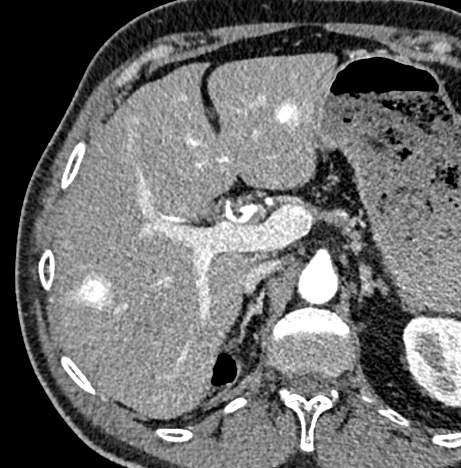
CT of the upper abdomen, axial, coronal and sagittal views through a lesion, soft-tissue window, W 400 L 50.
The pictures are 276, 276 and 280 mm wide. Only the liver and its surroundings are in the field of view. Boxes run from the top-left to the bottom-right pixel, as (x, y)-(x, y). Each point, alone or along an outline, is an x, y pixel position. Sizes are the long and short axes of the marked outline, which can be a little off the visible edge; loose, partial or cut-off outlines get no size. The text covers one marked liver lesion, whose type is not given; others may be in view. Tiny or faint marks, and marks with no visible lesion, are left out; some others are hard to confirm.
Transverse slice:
There is a rounded hyperattenuating lesion in the right lobe, measuring about 17 by 16 mm. It is hyperattenuating to the liver parenchyma by about 155 HU (245 versus 90 HU). Outline: (88, 279) (98, 279) (105, 285) (106, 299) (103, 303) (89, 306) (82, 299) (81, 287).
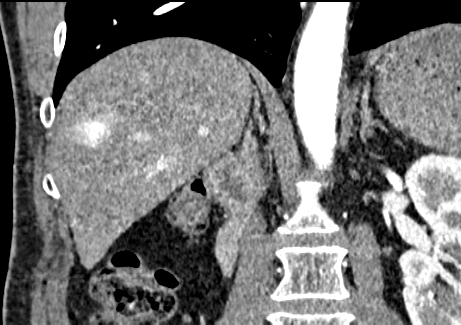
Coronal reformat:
It lies at (94, 128).
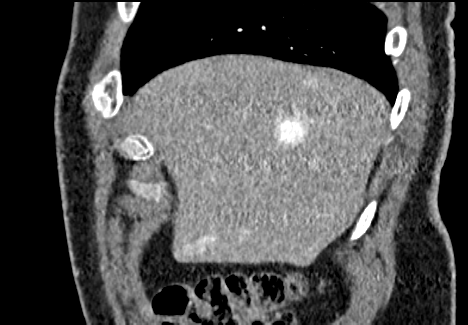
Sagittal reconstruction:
22 by 18 mm. Its edge follows (291, 115) (304, 115) (306, 129) (303, 132) (301, 140) (296, 140) (295, 143) (281, 143) (281, 131) (279, 130) (277, 121) (280, 120) (281, 117) (290, 117).
Summary: Rounded hyperattenuating lesion in the right lobe.